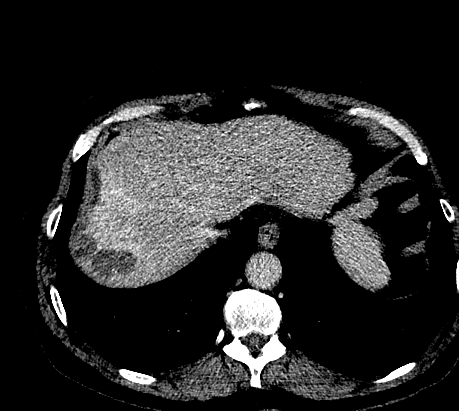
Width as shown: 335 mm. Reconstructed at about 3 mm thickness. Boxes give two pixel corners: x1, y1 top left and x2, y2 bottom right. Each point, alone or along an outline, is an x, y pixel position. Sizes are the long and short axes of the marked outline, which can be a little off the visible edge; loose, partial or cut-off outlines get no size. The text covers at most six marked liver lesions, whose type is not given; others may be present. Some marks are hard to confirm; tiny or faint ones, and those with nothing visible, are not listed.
CT abdomen, transverse slice, liver window, W 150 L 70.
On this image: Two marked liver lesions are seen on this slice. (1) Lobulated hypoattenuating lesion in the right liver lobe, abutting the liver capsule, 5.0 x 2.2 cm overall, outline 80,235 88,235 91,237 95,241 99,249 128,251 135,258 133,269 127,273 115,273 109,276 98,275 93,271 88,261 74,257 70,251 70,245 73,238. (2) Hypoattenuating lesion in the right hepatic lobe, at (92, 198). Lesion 1 measures about 45 HU against about 80 HU in the liver around it. It could be a cluster of lesions or two adjacent lesions that have merged.
Conclusion: Two liver lesions in the right lobe, the largest 5.0 cm on this slice.